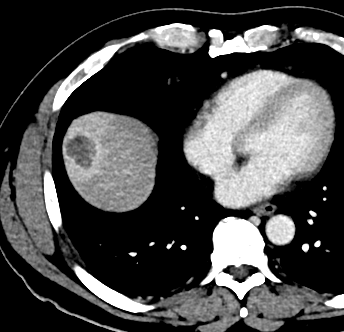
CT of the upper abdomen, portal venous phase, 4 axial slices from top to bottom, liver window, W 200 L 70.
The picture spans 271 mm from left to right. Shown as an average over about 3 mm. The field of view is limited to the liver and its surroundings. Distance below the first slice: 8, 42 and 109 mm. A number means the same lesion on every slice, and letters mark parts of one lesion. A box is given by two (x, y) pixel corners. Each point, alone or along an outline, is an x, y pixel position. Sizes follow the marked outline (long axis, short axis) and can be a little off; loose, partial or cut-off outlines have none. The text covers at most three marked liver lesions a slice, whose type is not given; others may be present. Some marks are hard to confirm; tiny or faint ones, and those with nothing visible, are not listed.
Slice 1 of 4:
(1) Rounded poorly enhancing, hypoattenuating focal lesion in the right hepatic lobe, about 27 x 23 mm. It measures about 50 HU against about 105 HU in the liver around it. Its margin is well defined. Its bounding box is (66, 135)-(94, 167).
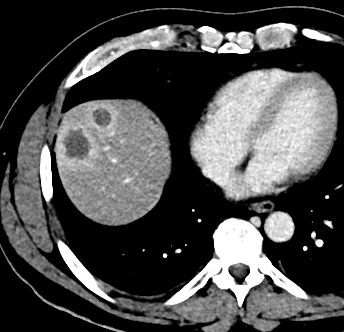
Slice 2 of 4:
Two focal liver lesions are marked on this slice. (1) Poorly enhancing, hypoattenuating lesion, 24 x 20 mm, in the right liver lobe, within (64, 130)-(89, 158). (2) 15 x 13 mm poorly enhancing, hypoattenuating lesion in the right hepatic lobe, within (93, 108)-(110, 125). Lesion 1 is hypoattenuating to the liver parenchyma by about 60 HU (45 versus 105 HU). It is well circumscribed.
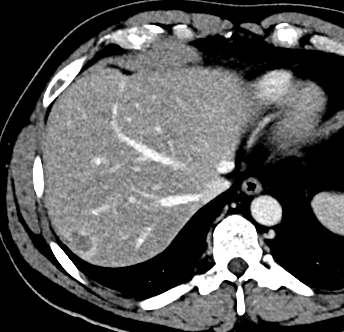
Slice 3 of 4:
(3) Hypoattenuating lesion in the right lobe, toward the back, about 19 x 14 mm. It measures about 65 HU against about 90 HU in the liver around it. Its bounding box is (71, 231)-(91, 251).
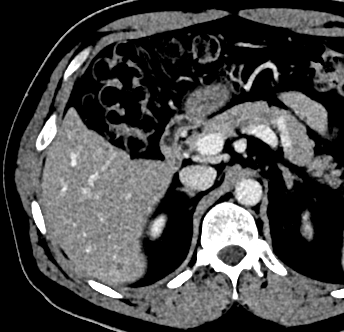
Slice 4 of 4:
(4) There is a hypoattenuating lesion in the right hepatic lobe, toward the back, measuring about 4 mm. At this size it is too small to characterize. Location on the image: (118, 265)-(121, 269).
Summary: Four liver lesions are marked in the scan in the right lobe. The largest has a longest axial diameter of 27 mm over all slices, spans 27 mm from top to bottom and holds about 8.1 mL. Total marked lesion volume is about 12 mL.